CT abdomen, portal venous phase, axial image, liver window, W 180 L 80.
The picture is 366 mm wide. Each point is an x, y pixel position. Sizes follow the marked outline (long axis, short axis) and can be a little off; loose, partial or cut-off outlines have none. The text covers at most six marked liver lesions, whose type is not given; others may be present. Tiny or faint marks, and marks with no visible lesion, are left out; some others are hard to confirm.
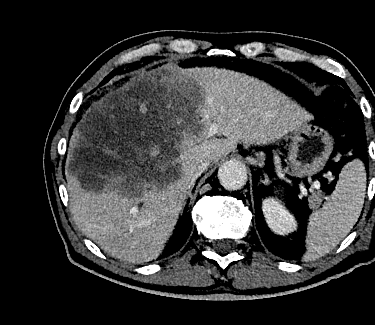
Description: This slice shows a hypoattenuating, poorly enhancing mass lesion mainly in the right lobe, about 156 by 108 mm. Its attenuation is about 40 HU; the adjacent liver is about 90 HU.
Summary: Hypoattenuating, poorly enhancing mass lesion, 15.6 cm, mainly in the right lobe.